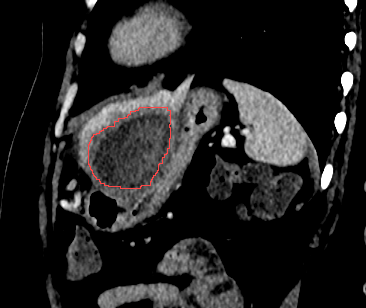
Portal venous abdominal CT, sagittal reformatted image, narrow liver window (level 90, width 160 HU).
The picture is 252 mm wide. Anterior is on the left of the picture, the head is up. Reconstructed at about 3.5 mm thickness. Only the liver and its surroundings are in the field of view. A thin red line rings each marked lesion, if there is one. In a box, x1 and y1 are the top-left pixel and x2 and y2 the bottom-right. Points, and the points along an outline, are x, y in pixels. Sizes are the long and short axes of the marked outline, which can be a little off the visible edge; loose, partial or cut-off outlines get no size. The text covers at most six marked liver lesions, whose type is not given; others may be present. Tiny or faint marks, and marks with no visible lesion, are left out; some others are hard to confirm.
Description: This plane shows an oval hypoattenuating, poorly enhancing mass in the left hepatic lobe, about 6.8 x 5.1 cm. It is hypoattenuating to the liver parenchyma by about 50 HU (50 versus 100 HU).
Impression: Oval hypoattenuating, poorly enhancing mass in the left hepatic lobe, up to 6.8 cm here.